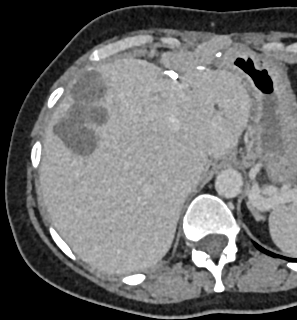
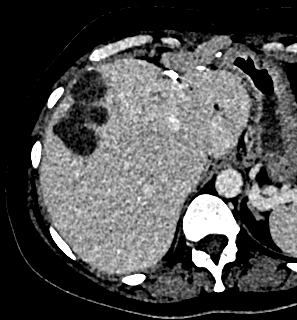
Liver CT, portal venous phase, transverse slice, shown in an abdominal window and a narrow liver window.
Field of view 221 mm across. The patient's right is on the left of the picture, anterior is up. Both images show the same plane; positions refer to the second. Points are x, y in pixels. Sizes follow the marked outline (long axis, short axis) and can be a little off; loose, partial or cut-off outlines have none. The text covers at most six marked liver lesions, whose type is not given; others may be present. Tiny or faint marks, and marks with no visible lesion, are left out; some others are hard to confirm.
Description: This slice shows a hypoattenuating lesion in the right liver lobe, about 6.4 x 3.3 cm. Its attenuation is about 35 HU; the adjacent liver is about 105 HU. It is partially enhancing, ranging from about 15 to 70 HU. It is well circumscribed.
IMPRESSION: Hypoattenuating lesion, 6.4 cm, in the right liver lobe.